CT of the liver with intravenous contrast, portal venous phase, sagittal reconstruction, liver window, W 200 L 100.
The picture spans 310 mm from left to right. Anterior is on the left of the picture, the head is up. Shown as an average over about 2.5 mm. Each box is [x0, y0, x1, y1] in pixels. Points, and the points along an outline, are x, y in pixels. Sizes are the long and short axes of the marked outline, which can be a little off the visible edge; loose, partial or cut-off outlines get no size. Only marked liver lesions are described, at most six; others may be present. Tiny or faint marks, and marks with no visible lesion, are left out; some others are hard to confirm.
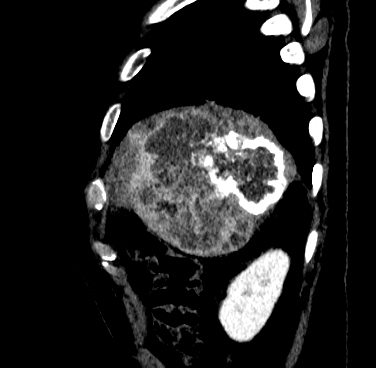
A large heterogeneous mass lesion is seen in the right lobe, subcapsular. It could be a cluster of lesions or two adjacent lesions that have merged. It contains markedly hyperattenuating material (over 300 HU) at (230, 185). Position: (223, 169).